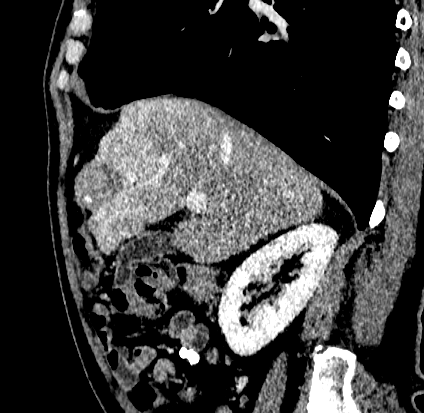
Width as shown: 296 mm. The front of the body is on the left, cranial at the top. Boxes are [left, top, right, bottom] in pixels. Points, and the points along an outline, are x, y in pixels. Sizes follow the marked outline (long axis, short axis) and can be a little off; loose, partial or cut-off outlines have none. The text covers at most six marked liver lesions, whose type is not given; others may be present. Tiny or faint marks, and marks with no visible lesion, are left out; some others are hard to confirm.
Portal venous abdominal CT, sagittal reconstruction, liver window, W 200 L 70.
One marked liver lesion appears as two separate parts on this plane. (1a) Ovoid hypoattenuating part, 37 by 28 mm, in the liver, outline 102,162 113,165 119,172 121,175 121,188 110,198 103,201 99,206 81,207 76,200 75,185 77,178 88,166 93,166. (1b) Part in the liver, at (155, 138). Part 1a is hypoattenuating to the liver parenchyma by about 20 HU (80 versus 100 HU). It shows heterogeneous contrast enhancement, from about 45 to 110 HU.